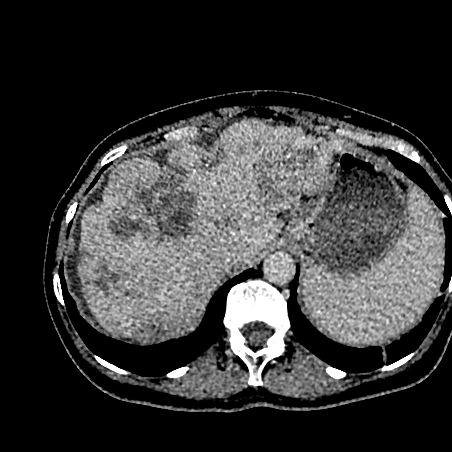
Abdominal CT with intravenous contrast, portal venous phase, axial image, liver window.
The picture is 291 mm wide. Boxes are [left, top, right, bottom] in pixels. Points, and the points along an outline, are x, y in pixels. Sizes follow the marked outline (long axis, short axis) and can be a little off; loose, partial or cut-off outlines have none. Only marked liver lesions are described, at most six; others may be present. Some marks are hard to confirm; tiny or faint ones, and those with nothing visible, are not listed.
- Findings: There are at least four marked areas on this slice; they are parts of at least three liver lesions. (1a) Large hypoattenuating part, mostly in the right hepatic lobe, at (159, 207). (2) Slightly hypoattenuating mass mostly in the left hepatic lobe, at (280, 182). (1b) Round hypoattenuating, poorly enhancing part, 20 by 17 mm, in the right liver lobe, outline 99,264 108,266 118,275 117,280 107,293 101,292 95,286 93,281 95,269. (3) Hypoattenuating lesion in the liver, at (212, 157).
- Appearance: Part 1a measures about 55 HU against about 90 HU in the liver around it. It is partially enhancing, ranging from about 25 to 90 HU.
- Impression: Multiple liver lesions in both lobes. All are hypoattenuating to the liver.